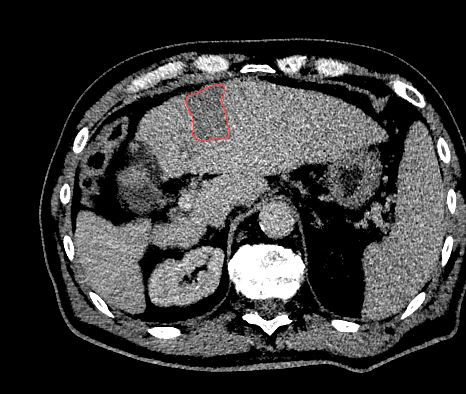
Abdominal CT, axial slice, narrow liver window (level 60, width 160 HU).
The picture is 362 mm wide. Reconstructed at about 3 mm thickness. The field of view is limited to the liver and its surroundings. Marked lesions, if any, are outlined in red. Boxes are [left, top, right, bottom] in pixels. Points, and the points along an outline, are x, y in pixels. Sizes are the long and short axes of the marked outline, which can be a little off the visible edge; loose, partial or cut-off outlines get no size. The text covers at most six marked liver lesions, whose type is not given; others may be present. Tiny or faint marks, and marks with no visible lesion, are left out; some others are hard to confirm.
FINDINGS: Hypoattenuating mass lesion in the liver, about 45 x 34 mm. It measures about 50 HU against about 70 HU in the liver around it.
Conclusion: Hypoattenuating mass lesion in the liver, 4.5 cm on this slice.